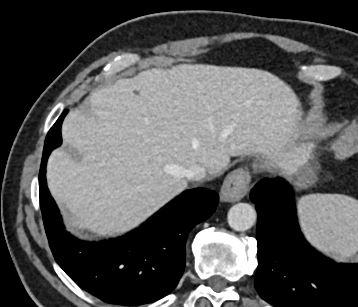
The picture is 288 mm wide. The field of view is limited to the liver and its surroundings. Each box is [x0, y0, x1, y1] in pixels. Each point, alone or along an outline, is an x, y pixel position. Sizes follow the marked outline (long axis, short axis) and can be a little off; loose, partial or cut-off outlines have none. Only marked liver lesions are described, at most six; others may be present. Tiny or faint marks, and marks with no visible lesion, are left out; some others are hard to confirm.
Portal venous liver CT, axial slice, soft-tissue window, W 400 L 50.
Hypoattenuating focal lesion in the liver, about 0.6 x 0.4 cm. At this size it is too small to characterize. Its edge follows 134,90 139,91 139,94 137,95 134,94 133,93.